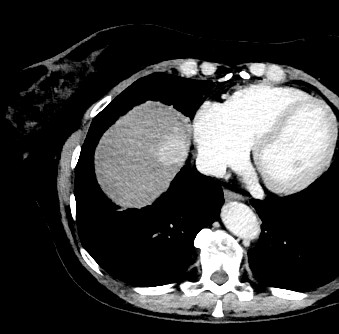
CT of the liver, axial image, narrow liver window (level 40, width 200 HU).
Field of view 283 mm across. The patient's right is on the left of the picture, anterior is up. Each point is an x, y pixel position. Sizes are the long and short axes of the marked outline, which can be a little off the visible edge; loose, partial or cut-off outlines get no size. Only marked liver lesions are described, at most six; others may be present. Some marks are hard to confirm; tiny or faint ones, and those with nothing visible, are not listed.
Findings: Hyperattenuating focal lesion in the liver. Its attenuation is about 90 HU; the adjacent liver is about 60 HU. Location on the image: (172, 152).
IMPRESSION: Hyperattenuating focal lesion in the liver on this slice.